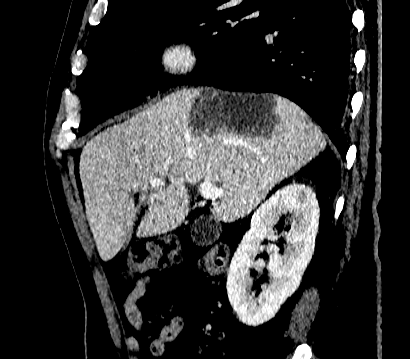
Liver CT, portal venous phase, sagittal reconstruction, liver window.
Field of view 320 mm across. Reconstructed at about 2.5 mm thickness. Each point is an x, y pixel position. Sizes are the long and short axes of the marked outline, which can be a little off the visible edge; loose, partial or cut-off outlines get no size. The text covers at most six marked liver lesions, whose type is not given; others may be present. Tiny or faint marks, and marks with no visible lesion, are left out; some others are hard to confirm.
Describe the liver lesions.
This plane shows a hypoattenuating lesion in the right lobe, about 7.1 x 4.1 cm.
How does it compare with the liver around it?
It measures about 30 HU against about 95 HU in the liver around it. It is well circumscribed.